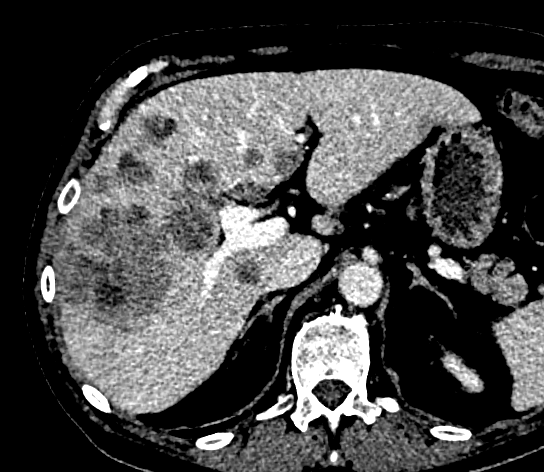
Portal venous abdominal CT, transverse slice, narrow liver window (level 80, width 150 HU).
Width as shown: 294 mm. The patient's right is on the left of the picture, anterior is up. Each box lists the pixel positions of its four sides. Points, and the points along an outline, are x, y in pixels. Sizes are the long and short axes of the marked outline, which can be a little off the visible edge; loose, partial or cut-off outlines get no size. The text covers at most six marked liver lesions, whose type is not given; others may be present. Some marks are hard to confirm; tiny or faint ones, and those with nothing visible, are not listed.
FINDINGS: This slice shows seven marked areas, which belong to five liver lesions. (1a) Lobulated hypoattenuating part, 10.8 x 6.2 cm overall, in the right lobe, outline (201, 161) (216, 175) (214, 233) (200, 250) (172, 246) (165, 253) (169, 285) (159, 308) (121, 331) (95, 319) (86, 306) (66, 302) (59, 289) (59, 257) (82, 223) (104, 206) (131, 205) (143, 206) (159, 221) (181, 188) (184, 169). (1b) Hypoattenuating part in the right hepatic lobe, toward the front, at (132, 170). (2) 1.5 x 1.4 cm round hypoattenuating lesion in the left lobe, abutting the liver capsule, within left=275, top=151, right=300, bottom=175. (3) 1.4 x 1.2 cm hypoattenuating, poorly enhancing lesion in the right liver lobe, within left=237, top=260, right=259, bottom=283. (1c) Hypoattenuating part in the right liver lobe, at (246, 190). (4) Hypoattenuating, poorly enhancing lesion, 1.0 x 1.0 cm, in the liver, within left=245, top=149, right=261, bottom=166. Part 1a's attenuation is about 65 HU; the adjacent liver is about 100 HU. It enhances only in part, measuring from about 35 to 90 HU. Its outline is notched, as when neighboring lesions touch.
IMPRESSION: Multiple liver lesions in both lobes. All are hypoattenuating to the liver.